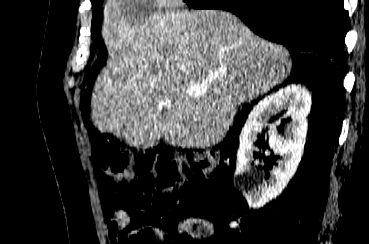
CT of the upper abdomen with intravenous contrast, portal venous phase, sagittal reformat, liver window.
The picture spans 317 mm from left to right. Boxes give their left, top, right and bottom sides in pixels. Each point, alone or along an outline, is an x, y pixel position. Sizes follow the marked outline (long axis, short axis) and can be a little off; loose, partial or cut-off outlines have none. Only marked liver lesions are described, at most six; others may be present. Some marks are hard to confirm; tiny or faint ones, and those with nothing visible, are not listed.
- Findings: A hypoattenuating lesion is seen in the liver.
- Appearance: Its attenuation is about 65 HU; the adjacent liver is about 95 HU.
- Position: It lies at (134, 12).
- Impression: Hypoattenuating lesion in the liver.